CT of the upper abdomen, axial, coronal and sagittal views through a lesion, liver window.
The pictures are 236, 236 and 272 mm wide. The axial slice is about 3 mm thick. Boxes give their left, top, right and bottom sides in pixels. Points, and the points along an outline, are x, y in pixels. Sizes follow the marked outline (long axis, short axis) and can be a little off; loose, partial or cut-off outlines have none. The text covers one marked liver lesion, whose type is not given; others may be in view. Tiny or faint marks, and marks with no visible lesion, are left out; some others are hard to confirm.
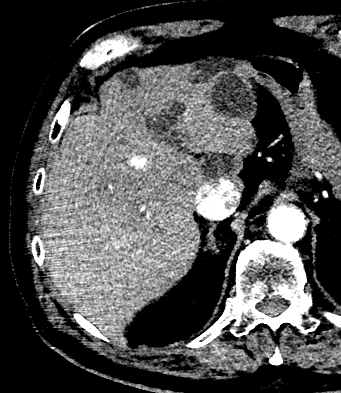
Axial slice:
An oval hypoattenuating lesion is seen in the liver; it measures about 2.5 x 1.8 cm on this slice. It measures about 5 HU against about 50 HU in the liver around it. Its edge follows (212, 153) (231, 155) (236, 162) (235, 168) (227, 175) (217, 178) (208, 177) (203, 173) (201, 164) (203, 158) (206, 155).
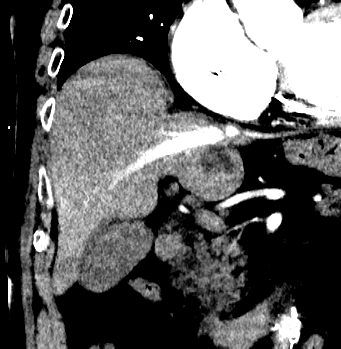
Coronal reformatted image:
2.5 x 1.7 cm. Its edge follows (217, 150) (230, 153) (234, 159) (236, 167) (230, 173) (207, 173) (204, 170) (201, 164) (201, 159) (206, 153) (216, 152).
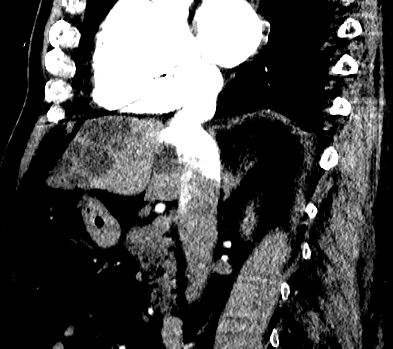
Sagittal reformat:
1.9 x 1.8 cm. Its edge follows (165, 150) (169, 150) (170, 152) (174, 153) (178, 167) (172, 173) (155, 173) (153, 170) (155, 156) (157, 153) (164, 152).
IMPRESSION: The lesion is 2.5 x 1.8 x 1.6 cm in extent (transverse x anteroposterior x craniocaudal), about 4 mL.